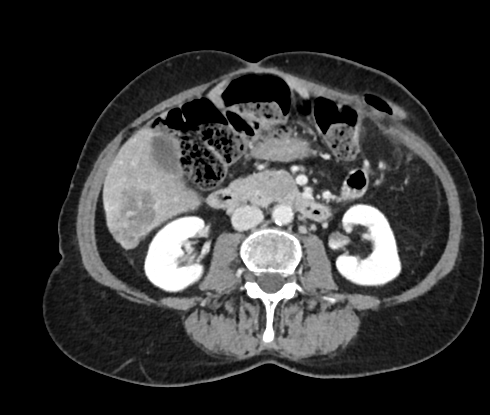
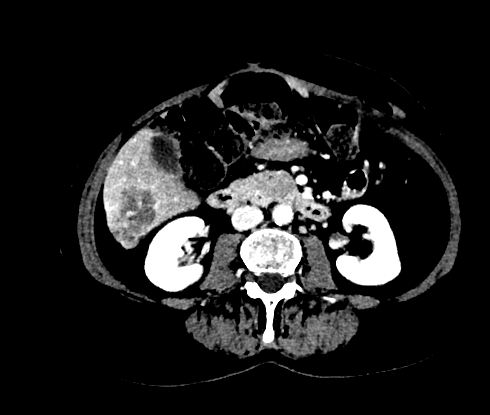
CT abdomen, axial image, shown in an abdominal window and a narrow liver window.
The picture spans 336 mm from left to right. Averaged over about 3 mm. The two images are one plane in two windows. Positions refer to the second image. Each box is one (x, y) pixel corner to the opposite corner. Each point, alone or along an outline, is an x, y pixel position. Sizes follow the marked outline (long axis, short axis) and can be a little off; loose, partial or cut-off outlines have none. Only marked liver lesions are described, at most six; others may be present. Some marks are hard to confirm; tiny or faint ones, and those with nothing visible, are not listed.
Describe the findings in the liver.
There is an oval hypoattenuating mass in the right hepatic lobe, measuring about 41 by 27 mm.
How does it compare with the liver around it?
Its attenuation is about 80 HU; the adjacent liver is about 115 HU. It is heterogeneous, ranging from about 60 to 115 HU.
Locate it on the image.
Its bounding box is (110, 189) to (155, 246).